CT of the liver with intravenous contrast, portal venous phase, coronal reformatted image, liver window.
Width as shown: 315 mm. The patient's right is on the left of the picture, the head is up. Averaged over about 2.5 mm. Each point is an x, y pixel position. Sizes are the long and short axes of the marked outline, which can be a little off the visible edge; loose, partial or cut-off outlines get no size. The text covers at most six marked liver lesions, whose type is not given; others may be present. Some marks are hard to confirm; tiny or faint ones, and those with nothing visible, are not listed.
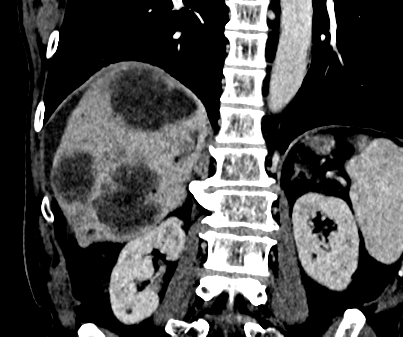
{"findings": "This plane shows three marked areas that join into one lesion outside it. (1a) 7.0 x 4.9 cm oval hypoattenuating part in the right liver lobe, at (141, 95). (1b) Hypoattenuating, poorly enhancing part, 5.9 x 5.2 cm, in the right hepatic lobe, at (125, 205). (1c) Hypoattenuating, poorly enhancing part, 4.1 x 3.4 cm, in the right liver lobe, at (74, 180).", "appearance": "Part 1a is hypoattenuating to the liver parenchyma by about 55 HU (30 versus 85 HU)."}